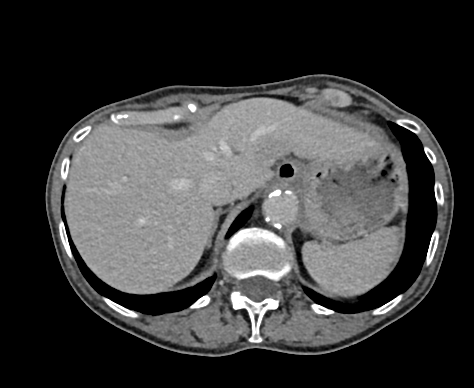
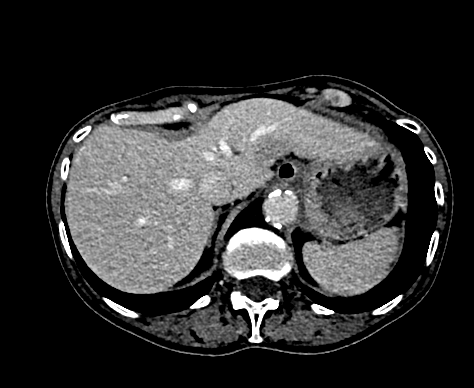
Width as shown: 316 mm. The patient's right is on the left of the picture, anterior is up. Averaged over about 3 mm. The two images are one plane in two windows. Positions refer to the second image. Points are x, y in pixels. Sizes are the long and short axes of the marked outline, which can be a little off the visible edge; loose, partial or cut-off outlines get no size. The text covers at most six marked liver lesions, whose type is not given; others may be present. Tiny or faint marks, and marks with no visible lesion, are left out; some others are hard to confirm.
Liver CT with intravenous contrast, portal venous phase, transverse slice, shown in an abdominal window and a narrow liver window.
There is a hypoattenuating focal lesion in the liver. Its attenuation is about 80 HU; the adjacent liver is about 100 HU. It lies at (269, 150).